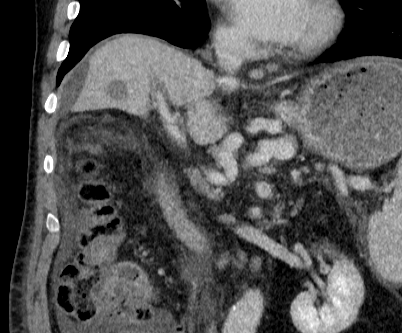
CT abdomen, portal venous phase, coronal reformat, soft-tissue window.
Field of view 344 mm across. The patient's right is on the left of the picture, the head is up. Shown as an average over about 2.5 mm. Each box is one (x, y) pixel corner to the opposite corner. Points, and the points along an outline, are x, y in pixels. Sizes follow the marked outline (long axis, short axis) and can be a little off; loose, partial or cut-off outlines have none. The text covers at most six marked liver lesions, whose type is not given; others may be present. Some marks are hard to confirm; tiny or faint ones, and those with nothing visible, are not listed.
Findings: There is a hypoattenuating, poorly enhancing lesion in the liver, measuring about 20 x 18 mm. It is hypoattenuating to the liver parenchyma by about 50 HU (50 versus 100 HU). Its edge follows 114,79 119,79 120,81 125,83 127,95 123,100 115,100 114,98 112,98 107,94 106,89 108,84.
IMPRESSION: Hypoattenuating, poorly enhancing lesion, 2.0 cm, in the liver.